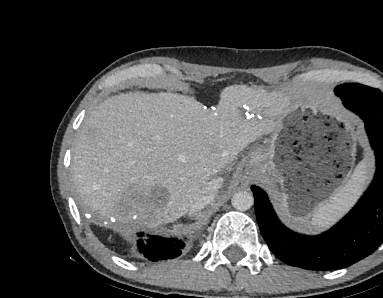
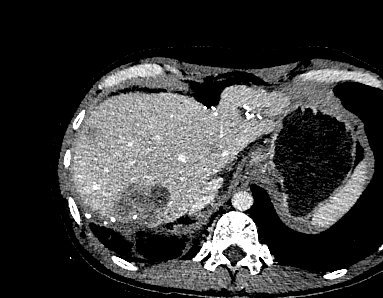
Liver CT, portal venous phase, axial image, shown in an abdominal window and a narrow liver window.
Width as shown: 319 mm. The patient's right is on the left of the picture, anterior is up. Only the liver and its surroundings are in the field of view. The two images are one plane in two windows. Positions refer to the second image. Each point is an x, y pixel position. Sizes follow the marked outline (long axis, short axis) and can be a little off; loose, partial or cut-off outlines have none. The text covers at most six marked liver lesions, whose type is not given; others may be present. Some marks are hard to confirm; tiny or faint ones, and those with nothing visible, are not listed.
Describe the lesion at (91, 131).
Hypoattenuating focal lesion in the right liver lobe, about 10 by 9 mm. It measures about 65 HU against about 90 HU in the liver around it.
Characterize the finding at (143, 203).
Oval poorly enhancing, hypoattenuating lesion in the right lobe, posteriorly, about 47 by 34 mm. It measures about 60 HU against about 90 HU in the liver around it.